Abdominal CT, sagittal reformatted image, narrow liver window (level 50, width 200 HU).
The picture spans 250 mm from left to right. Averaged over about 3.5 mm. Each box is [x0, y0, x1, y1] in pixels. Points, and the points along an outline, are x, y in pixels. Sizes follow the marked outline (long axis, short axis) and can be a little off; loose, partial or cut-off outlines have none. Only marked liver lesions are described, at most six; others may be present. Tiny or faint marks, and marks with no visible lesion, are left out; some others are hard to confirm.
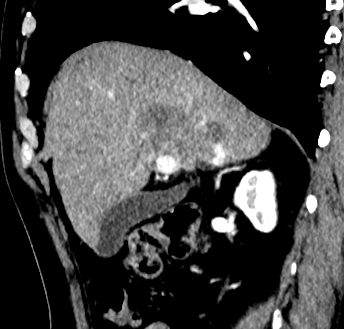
On this image: This plane shows a large hypoattenuating lesion in the liver. It is hypoattenuating to the liver parenchyma by about 20 HU (50 versus 70 HU). Its outline is notched, as when neighboring lesions touch. It lies at (165, 127).
IMPRESSION: Large hypoattenuating lesion in the liver on this plane.